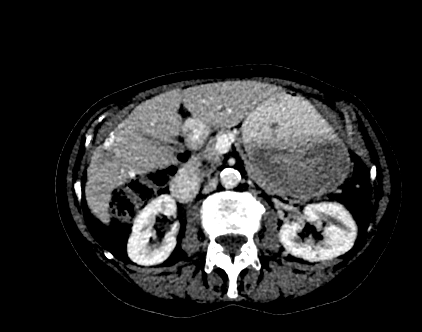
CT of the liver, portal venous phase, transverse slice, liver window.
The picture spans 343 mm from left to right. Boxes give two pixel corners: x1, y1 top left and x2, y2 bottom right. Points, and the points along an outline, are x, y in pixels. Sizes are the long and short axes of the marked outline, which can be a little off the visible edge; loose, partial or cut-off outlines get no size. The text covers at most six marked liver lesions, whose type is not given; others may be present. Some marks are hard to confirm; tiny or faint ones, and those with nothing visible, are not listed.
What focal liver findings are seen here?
There is a rounded hypoattenuating lesion in the right lobe, measuring about 11 x 10 mm.
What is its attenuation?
It is hypoattenuating to the liver parenchyma by about 25 HU (85 versus 110 HU).
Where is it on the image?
Its bounding box is x1=101 y1=150 x2=113 y2=161.